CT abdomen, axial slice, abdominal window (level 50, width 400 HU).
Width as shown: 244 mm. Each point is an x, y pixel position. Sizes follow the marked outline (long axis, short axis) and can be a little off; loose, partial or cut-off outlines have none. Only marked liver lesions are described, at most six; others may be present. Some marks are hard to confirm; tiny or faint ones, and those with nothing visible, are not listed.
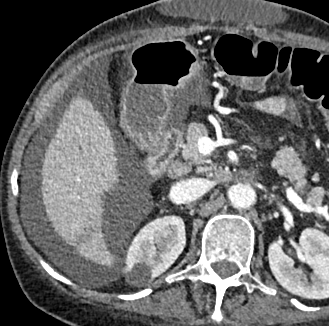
This slice shows a hypoattenuating lesion in the right hepatic lobe, posteriorly. This slice passes near its lower end. It is hypoattenuating to the liver parenchyma by about 35 HU (80 versus 115 HU). Position: (82, 238).